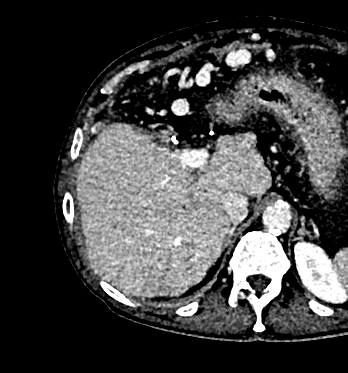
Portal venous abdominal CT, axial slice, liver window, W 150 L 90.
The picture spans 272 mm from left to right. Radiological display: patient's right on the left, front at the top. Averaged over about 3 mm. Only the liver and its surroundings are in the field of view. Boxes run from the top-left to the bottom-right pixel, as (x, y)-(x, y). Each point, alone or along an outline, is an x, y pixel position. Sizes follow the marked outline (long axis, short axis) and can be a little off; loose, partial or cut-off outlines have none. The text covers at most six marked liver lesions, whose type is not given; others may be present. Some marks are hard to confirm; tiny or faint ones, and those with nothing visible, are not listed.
Description: No marked lesion here. Liver attenuation is about 110 HU.